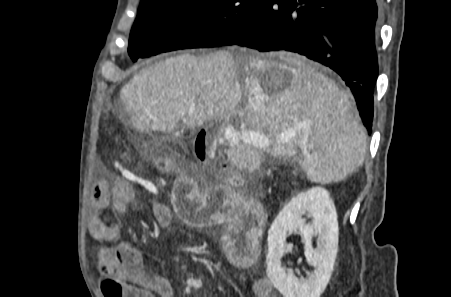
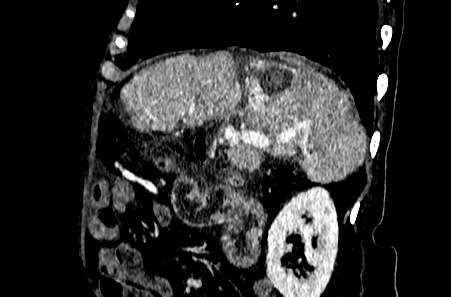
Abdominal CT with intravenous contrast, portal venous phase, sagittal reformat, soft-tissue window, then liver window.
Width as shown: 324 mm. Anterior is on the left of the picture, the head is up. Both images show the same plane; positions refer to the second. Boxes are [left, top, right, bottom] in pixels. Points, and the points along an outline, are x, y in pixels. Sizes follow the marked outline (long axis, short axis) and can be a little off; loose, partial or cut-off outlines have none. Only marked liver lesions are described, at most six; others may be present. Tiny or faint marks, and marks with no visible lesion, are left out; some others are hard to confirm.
- Findings: This plane shows a hypoattenuating lesion in the right liver lobe.
- Appearance: It measures about 50 HU against about 85 HU in the liver around it. It enhances only in part, measuring from about 25 to 90 HU.
- Position: It lies at (272, 75).
- Impression: Hypoattenuating lesion in the right liver lobe on this plane.